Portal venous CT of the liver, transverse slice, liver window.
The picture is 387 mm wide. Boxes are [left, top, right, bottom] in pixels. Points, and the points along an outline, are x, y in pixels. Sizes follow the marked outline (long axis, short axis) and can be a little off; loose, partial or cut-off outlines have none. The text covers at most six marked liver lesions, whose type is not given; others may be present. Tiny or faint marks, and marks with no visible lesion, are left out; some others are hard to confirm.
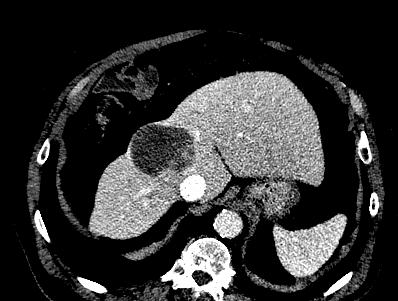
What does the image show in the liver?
A hypoattenuating mass lesion is seen in the liver; it measures about 63 x 50 mm on this slice.
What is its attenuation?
It measures about 35 HU against about 105 HU in the liver around it. It is well circumscribed.
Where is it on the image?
Position: [131, 125, 194, 175].